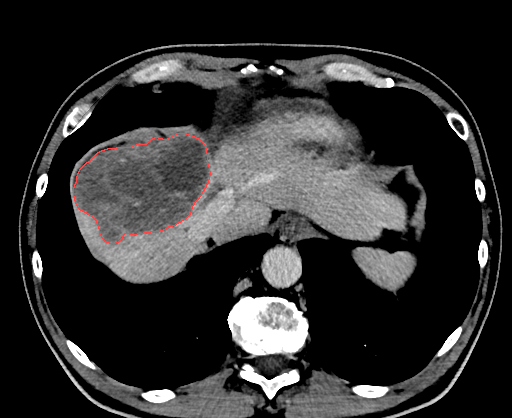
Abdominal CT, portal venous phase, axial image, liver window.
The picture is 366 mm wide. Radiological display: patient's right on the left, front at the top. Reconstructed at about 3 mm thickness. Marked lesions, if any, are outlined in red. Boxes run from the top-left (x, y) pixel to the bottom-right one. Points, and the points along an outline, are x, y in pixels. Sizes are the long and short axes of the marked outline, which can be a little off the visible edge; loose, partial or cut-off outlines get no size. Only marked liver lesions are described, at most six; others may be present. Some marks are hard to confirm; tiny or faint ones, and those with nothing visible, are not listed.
On this image: A hypoattenuating, poorly enhancing mass is seen mainly in the right lobe; it measures about 10.0 x 6.4 cm on this slice. It is hypoattenuating to the liver parenchyma by about 45 HU (50 versus 95 HU).
Impression: Hypoattenuating, poorly enhancing mass mainly in the right lobe, 10.0 cm on this slice.